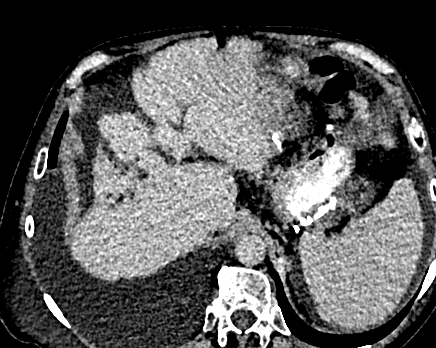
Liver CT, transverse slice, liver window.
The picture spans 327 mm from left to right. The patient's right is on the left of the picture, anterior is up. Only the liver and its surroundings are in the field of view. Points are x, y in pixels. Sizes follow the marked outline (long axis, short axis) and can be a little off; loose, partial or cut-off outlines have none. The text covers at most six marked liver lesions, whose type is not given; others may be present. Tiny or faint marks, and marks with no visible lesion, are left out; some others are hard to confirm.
Description: There is a heterogeneous mass in the right liver lobe. Its attenuation is heterogeneous, from about 20 to 105 HU. Location on the image: (119, 179).
Conclusion: Heterogeneous mass in the right liver lobe on this slice.